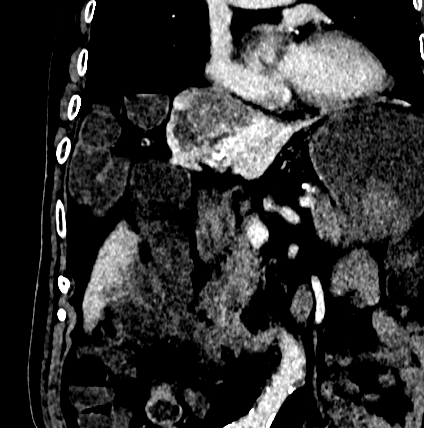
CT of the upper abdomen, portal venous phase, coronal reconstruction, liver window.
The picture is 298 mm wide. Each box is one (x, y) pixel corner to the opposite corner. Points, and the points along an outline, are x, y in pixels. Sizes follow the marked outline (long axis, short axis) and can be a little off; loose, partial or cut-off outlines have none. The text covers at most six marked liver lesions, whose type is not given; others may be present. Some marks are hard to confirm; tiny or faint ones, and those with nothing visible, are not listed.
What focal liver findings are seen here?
Large lesion in the liver.
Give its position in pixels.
Location on the image: (208, 119).